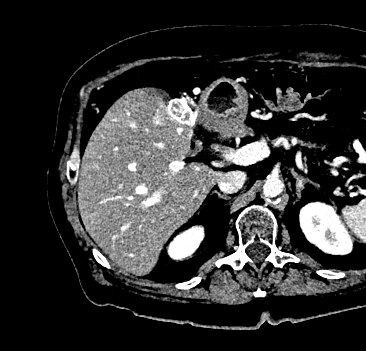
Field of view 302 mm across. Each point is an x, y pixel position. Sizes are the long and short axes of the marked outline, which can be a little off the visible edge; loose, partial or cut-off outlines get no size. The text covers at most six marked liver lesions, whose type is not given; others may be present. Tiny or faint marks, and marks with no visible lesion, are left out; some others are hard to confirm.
Liver CT, transverse slice, liver window, W 180 L 60.
FINDINGS: Two focal liver lesions are marked on this slice. (1) Hyperattenuating lesion, in the liver, at (177, 108). (2) Hypoattenuating lesion in the right hepatic lobe, anteriorly, at (152, 93). It is larger on the slices above. Lesion 1 measures about 110 HU against about 80 HU in the liver around it. A markedly hyperattenuating focus of over 500 HU lies within it.
Summary: Multiple liver lesions.